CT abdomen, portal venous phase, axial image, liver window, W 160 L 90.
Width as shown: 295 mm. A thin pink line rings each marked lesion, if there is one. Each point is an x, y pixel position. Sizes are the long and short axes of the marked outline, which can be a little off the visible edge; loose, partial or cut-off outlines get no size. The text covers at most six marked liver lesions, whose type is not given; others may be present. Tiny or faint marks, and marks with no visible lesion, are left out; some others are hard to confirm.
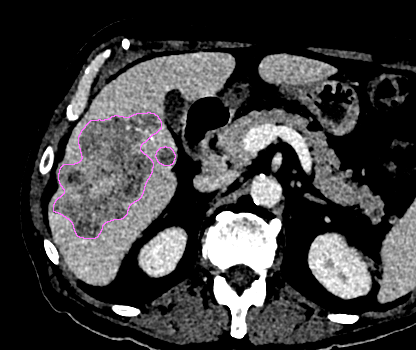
{"findings": "This slice shows two marked areas that join into one lesion outside it. (1a) Lobulated hypoattenuating part, 10.1 x 5.7 cm overall, in the right liver lobe, at (112, 174). (1b) Round hypoattenuating part, 1.3 x 1.2 cm, in the liver, at (165, 155).", "appearance": "Part 1a is hypoattenuating to the liver parenchyma by about 30 HU (80 versus 110 HU). It could be a cluster of lesions or two adjacent lesions that have merged."}